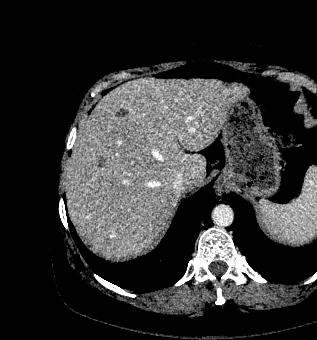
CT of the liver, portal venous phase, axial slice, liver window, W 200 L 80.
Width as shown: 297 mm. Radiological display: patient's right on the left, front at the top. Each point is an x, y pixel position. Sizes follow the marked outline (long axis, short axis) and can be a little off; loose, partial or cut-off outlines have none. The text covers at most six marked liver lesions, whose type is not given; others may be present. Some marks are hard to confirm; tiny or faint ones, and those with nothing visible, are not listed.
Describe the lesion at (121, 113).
Oval hypoattenuating lesion in the liver, about 12 by 8 mm. Its attenuation is about 40 HU; the adjacent liver is about 95 HU.
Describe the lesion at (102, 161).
Hypoattenuating, poorly enhancing lesion in the right hepatic lobe. This slice passes near its lower end. It measures about 60 HU against about 95 HU in the liver around it.
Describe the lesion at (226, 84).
Hypoattenuating lesion in the left hepatic lobe.